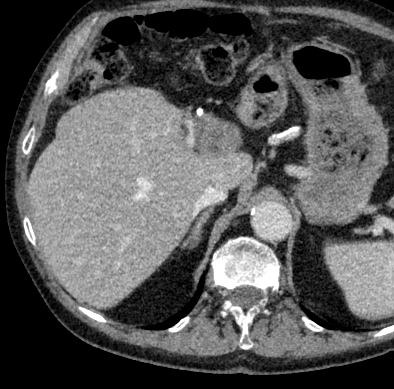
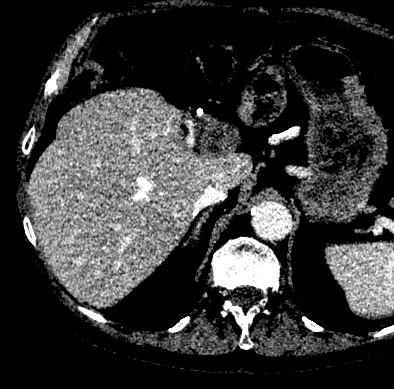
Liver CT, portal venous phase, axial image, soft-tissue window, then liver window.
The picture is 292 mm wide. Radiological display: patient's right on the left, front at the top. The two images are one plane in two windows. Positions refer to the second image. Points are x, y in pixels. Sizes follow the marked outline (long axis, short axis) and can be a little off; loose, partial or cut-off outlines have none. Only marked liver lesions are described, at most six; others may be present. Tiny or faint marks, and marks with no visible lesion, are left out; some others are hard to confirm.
There is a rounded hypoattenuating, poorly enhancing lesion mostly in the left hepatic lobe, subcapsular, measuring about 3.1 x 2.6 cm. Its attenuation is about 55 HU; the adjacent liver is about 100 HU.